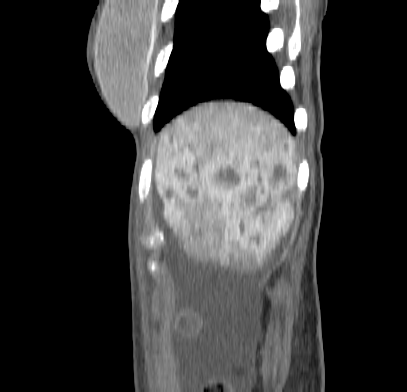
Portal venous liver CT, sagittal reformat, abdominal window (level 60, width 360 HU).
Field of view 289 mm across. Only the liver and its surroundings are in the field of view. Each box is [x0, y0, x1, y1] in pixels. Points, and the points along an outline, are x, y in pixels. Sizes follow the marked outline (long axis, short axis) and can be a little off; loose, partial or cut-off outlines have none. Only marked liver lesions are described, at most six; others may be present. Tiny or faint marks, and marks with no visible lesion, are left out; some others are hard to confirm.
Description: This plane shows at least nine marked areas, which belong to at least four liver lesions. (1a) Hypoattenuating part, in the right hepatic lobe, at (202, 222). (1b) 19 x 18 mm round hypoattenuating part in the right lobe, within [213, 165, 238, 189]. (1c) Hypoattenuating part in the right hepatic lobe, toward the back, at (279, 177). (1d) Hypoattenuating part, in the right lobe, at (247, 199). (2) Hypoattenuating lesion, in the right liver lobe, at (174, 196). (3a) Hypoattenuating part, 9 mm, in the right hepatic lobe, within [174, 165, 187, 176]. Part 1a's attenuation is about 105 HU; the adjacent liver is about 135 HU.
Summary: Multiple liver lesions in the right lobe. All are hypoattenuating to the liver.